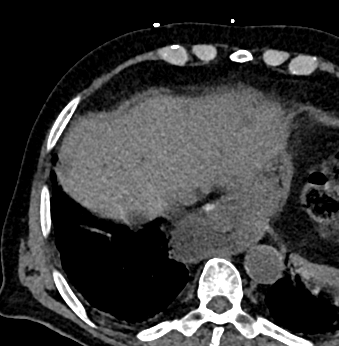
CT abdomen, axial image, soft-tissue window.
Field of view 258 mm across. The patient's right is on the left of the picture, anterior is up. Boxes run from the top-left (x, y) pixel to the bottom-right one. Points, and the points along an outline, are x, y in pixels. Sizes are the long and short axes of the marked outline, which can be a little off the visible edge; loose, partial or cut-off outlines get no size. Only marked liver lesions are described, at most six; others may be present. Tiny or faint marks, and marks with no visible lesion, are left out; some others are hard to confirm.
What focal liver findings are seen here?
This slice shows a lesion in the right liver lobe, subcapsular. It is larger on the slices below.
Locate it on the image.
It lies at (136, 216).